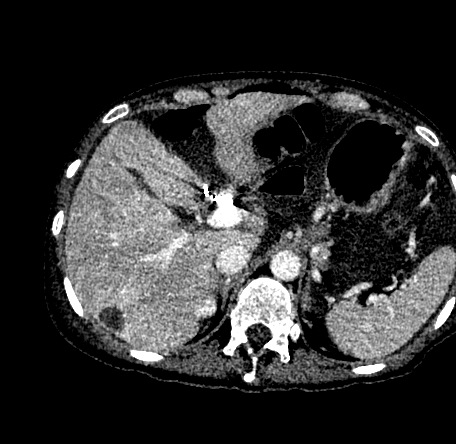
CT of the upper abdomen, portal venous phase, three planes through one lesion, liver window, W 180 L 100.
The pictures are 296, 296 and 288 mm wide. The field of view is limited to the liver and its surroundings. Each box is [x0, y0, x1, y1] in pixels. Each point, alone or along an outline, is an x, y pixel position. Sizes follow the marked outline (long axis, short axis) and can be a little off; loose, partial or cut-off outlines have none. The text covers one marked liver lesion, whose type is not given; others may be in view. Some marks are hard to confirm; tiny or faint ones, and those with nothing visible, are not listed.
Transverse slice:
Poorly enhancing, hypoattenuating lesion in the right hepatic lobe, posteriorly, about 17 x 14 mm. Its attenuation is about 45 HU; the adjacent liver is about 120 HU. Its margin is well defined. Its edge follows 109,307 115,307 121,312 123,319 121,328 110,328 101,321 99,316 100,313 105,308.
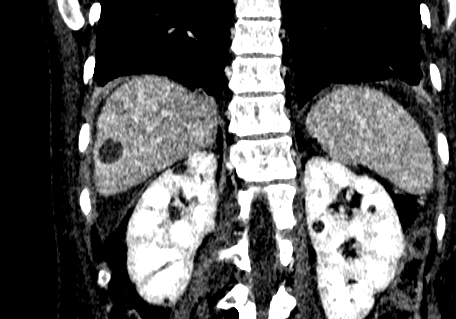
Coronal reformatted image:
17 x 15 mm. Its outline runs through 107,139 117,140 121,145 122,153 117,161 101,161 99,151 102,143.
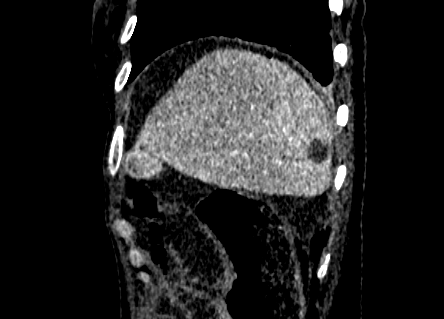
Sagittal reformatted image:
16 x 14 mm. Its outline runs through 315,139 322,140 328,147 327,158 322,162 312,161 307,153 307,148 312,140.
Conclusion: The lesion spans 16 mm transverse, 15 mm anteroposterior and 16 mm craniocaudal, volume about 1.9 mL.